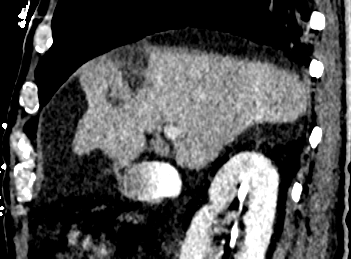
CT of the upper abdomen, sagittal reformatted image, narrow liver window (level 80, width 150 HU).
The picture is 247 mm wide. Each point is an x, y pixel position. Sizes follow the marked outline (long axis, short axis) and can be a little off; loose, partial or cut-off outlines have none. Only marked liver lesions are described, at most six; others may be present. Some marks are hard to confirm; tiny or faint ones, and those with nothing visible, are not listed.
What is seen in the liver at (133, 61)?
Hypoattenuating lesion in the liver, subcapsular, about 38 by 29 mm. It measures about 45 HU against about 95 HU in the liver around it.
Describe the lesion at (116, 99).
Oval hypoattenuating lesion in the liver, about 16 by 10 mm. It measures about 60 HU against about 95 HU in the liver around it.